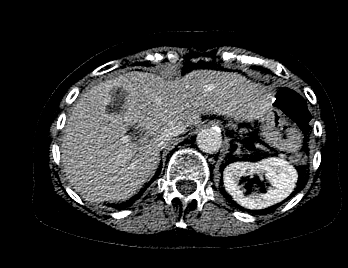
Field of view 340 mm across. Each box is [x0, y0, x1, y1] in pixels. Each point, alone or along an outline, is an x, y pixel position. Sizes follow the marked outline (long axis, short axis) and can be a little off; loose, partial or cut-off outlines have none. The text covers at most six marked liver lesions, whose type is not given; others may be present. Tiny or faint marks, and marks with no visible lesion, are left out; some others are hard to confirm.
Liver CT with intravenous contrast, portal venous phase, axial slice, liver window.
FINDINGS: Two focal liver lesions are marked on this slice. (1) Hypoattenuating, poorly enhancing focal lesion, mainly in the right lobe, at (118, 95). This slice passes near its upper end. (2) Poorly enhancing, hypoattenuating lesion, mostly in the right hepatic lobe, at (138, 134). Lesion 1 is hypoattenuating to the liver parenchyma by about 50 HU (45 versus 95 HU).
IMPRESSION: Multiple liver lesions in the right lobe.